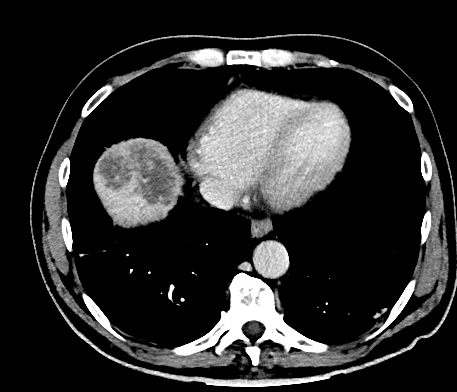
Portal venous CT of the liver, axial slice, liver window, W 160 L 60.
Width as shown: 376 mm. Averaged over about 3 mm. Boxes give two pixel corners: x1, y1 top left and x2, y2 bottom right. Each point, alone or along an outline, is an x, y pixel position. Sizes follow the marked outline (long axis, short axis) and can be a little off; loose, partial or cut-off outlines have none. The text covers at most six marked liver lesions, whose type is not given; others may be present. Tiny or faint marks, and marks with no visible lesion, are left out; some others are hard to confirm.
There is a large poorly enhancing, hypoattenuating mass lesion mainly in the right lobe, subcapsular. This slice passes near its upper end. It is hypoattenuating to the liver parenchyma by about 40 HU (60 versus 100 HU). Position: (134, 166).